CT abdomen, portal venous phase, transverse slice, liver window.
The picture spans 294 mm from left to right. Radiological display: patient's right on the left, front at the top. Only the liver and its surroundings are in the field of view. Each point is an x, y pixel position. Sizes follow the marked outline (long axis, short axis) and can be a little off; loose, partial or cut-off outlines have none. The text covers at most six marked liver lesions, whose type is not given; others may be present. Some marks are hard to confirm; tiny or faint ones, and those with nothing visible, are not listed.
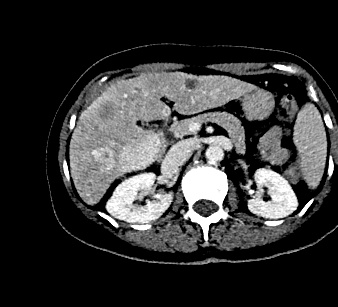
Four focal liver lesions are marked on this slice. (1) Hyperattenuating lesion mainly in the right lobe, at (146, 151). (2) Almost isoattenuating lesion in the right lobe, at (105, 156). (3) Hypoattenuating lesion, 10 by 10 mm, in the left lobe, at (191, 83). (4) Hypoattenuating lesion, in the right hepatic lobe, toward the front, at (106, 112). This slice passes near its upper end. Lesion 1 measures about 130 HU against about 100 HU in the liver around it.